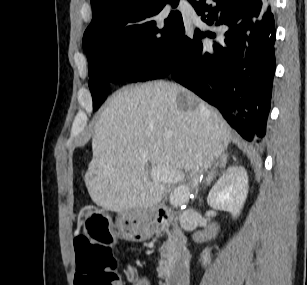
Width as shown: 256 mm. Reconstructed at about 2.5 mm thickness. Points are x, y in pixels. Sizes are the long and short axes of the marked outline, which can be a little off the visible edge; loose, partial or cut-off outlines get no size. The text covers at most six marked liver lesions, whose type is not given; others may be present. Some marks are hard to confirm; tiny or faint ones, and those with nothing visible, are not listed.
CT of the liver, sagittal reformatted image, soft-tissue window.
Description: This plane shows a hypoattenuating focal lesion in the right lobe, subcapsular, about 21 by 17 mm. It is hypoattenuating to the liver parenchyma by about 45 HU (55 versus 100 HU).
Summary: Hypoattenuating focal lesion in the right lobe, up to 2.1 cm here.